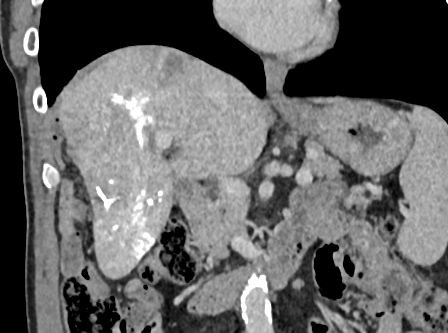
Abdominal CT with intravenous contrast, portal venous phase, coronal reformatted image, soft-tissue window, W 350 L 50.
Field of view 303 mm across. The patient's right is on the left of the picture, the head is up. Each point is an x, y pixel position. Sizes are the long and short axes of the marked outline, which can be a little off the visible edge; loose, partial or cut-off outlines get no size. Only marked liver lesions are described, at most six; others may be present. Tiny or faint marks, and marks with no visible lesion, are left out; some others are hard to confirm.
Description: A hypoattenuating lesion is seen in the liver. It is hypoattenuating to the liver parenchyma by about 30 HU (70 versus 100 HU). It enhances unevenly, from about 45 to 100 HU. Position: (172, 68).
Impression: Hypoattenuating lesion in the liver.